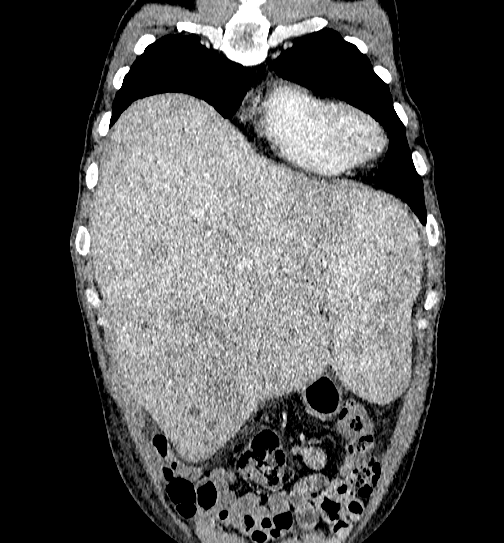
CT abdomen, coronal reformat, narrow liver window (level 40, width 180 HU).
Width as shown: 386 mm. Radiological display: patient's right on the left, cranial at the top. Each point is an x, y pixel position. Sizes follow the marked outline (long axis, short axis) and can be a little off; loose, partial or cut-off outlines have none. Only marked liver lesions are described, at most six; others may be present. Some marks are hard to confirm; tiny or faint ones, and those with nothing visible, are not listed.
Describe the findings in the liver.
This plane shows at least five marked liver lesions. (1) Mildly hypoattenuating lesion, mainly in the left lobe, at (192, 321). (2) Faintly hypoattenuating focal lesion, in the liver, at (156, 252). (3) Hypoattenuating lesion, 9 x 7 mm, in the liver, at (194, 411). (4) Hypoattenuating lesion, in the liver, at (146, 325). (5) 8 x 6 mm hypoattenuating lesion in the liver, at (210, 424). Lesion 5 is too small to characterize.
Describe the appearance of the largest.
Lesion 1 is hypoattenuating to the liver parenchyma by about 10 HU (60 versus 70 HU).